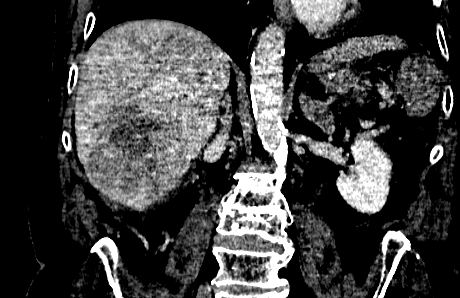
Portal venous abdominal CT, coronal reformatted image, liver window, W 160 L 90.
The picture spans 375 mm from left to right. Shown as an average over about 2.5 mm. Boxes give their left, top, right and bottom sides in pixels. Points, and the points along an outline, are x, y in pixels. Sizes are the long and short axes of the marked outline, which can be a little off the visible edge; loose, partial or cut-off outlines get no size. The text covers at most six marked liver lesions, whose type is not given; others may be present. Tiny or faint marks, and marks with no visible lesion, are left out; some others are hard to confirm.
There is a large lobulated hypoattenuating lesion in the right lobe. Its attenuation is about 80 HU; the adjacent liver is about 105 HU. It shows heterogeneous contrast enhancement, from about 40 to 110 HU. Its outline is notched, as when neighboring lesions touch. It lies at (140, 159).